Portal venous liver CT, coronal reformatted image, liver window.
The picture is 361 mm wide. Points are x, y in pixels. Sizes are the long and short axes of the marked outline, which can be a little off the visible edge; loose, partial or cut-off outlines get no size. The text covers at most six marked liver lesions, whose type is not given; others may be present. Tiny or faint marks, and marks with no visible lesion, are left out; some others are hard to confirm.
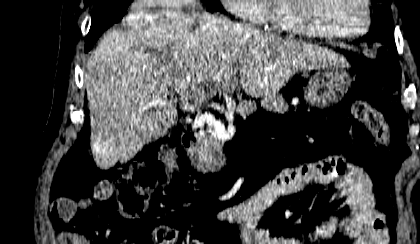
- Findings: Hypoattenuating lesion in the liver. Only its margin lies in this plane.
- Position: (193, 27).
- Impression: Hypoattenuating lesion in the liver on this plane.